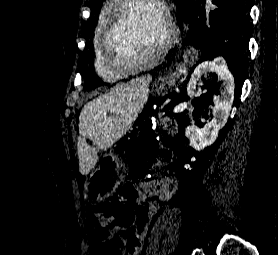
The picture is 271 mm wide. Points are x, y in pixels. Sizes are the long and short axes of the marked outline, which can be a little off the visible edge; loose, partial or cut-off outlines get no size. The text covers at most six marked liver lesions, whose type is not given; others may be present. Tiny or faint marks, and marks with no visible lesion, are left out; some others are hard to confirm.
Portal venous CT of the liver, sagittal reconstruction, narrow liver window (level 110, width 150 HU).
Description: This plane shows a hypoattenuating focal lesion in the left lobe, about 8 by 6 mm. At this size it is too small to characterize. Location on the image: (88, 141).
IMPRESSION: Hypoattenuating focal lesion, 8 mm, in the left lobe.